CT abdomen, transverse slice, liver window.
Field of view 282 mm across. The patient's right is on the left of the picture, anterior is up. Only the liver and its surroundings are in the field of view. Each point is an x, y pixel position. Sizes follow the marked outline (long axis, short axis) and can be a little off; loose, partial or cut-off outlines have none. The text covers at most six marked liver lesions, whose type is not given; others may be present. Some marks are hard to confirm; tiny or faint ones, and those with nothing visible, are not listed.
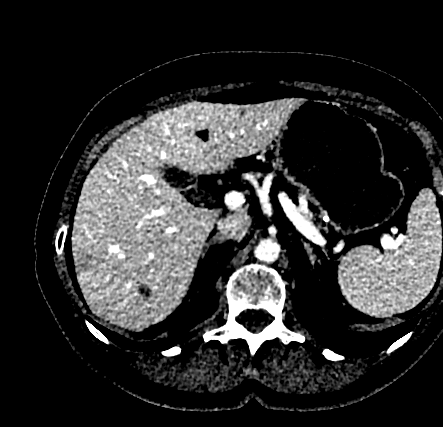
This slice shows at least two marked liver lesions. (1) Hypoattenuating lesion, in the right lobe, at (88, 259). (2) 8 x 6 mm hypoattenuating focal lesion in the right lobe, toward the back, at (144, 291).